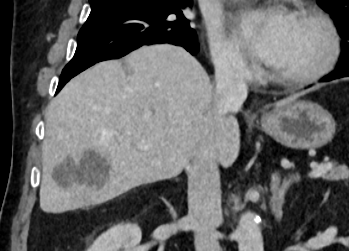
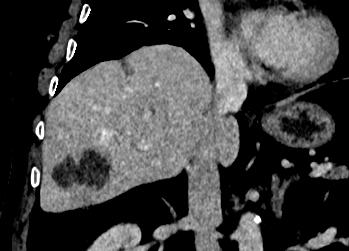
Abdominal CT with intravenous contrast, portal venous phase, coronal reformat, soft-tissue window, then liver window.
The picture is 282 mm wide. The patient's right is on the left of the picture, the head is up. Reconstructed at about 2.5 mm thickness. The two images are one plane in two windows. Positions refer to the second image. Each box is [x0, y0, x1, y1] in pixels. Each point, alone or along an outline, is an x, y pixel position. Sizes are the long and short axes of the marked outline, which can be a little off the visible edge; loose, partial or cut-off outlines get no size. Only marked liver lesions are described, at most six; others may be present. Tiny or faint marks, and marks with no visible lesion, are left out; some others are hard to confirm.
FINDINGS: An ovoid hypoattenuating mass lesion is seen in the right liver lobe; it measures about 4.8 x 3.4 cm on this plane. Its attenuation is about 30 HU; the adjacent liver is about 95 HU. Its edge follows 88,148 91,148 92,150 96,150 102,153 107,158 110,170 109,178 105,185 98,189 90,188 84,189 80,187 64,188 58,186 52,177 53,168 63,161 67,156 70,156 75,160 83,151 87,150.
Summary: Ovoid hypoattenuating mass lesion, 4.8 cm, in the right liver lobe.